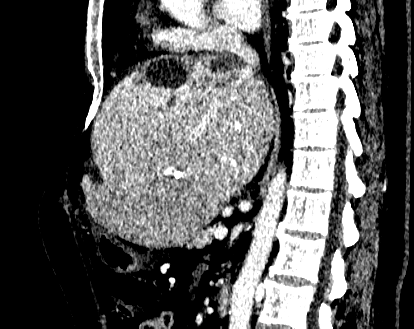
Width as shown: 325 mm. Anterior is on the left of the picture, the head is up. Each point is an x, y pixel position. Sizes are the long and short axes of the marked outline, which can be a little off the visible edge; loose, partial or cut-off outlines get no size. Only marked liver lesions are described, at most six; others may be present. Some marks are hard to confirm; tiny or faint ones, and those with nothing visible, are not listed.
CT of the liver, portal venous phase, sagittal reformat, liver window, W 150 L 80.
- Findings: This plane shows three marked areas, which belong to two liver lesions. (1a) Lobulated hypoattenuating part in the left lobe, at (164, 76). This plane passes near its edge. (1b) Hypoattenuating part, in the liver, at (222, 68). Only its margin lies in this plane. (2) 19 by 12 mm hypoattenuating lesion in the left lobe, subcapsular, at (92, 171).
- Appearance: Part 1a's attenuation is about 20 HU; the adjacent liver is about 110 HU. It enhances only in part. It may consist of adjoining lesions. Its margin is well defined.
- Impression: Multiple liver lesions. All are hypoattenuating to the liver.